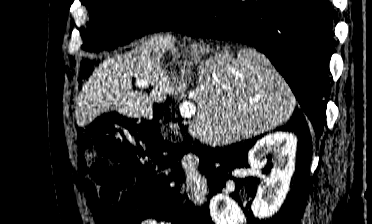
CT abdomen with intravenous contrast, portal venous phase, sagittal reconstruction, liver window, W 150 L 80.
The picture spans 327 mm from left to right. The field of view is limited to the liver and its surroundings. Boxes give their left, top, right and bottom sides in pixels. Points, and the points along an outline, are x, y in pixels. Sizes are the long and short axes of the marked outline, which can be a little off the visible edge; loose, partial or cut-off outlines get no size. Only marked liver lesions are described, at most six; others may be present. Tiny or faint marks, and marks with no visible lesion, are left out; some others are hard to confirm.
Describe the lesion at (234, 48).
Hypoattenuating focal lesion in the right hepatic lobe, subcapsular.
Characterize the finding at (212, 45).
Hypoattenuating focal lesion in the right liver lobe, subcapsular. This plane passes near its edge.
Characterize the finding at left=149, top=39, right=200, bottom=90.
Lobulated hypoattenuating, poorly enhancing lesion mostly in the right hepatic lobe, about 54 by 36 mm overall. It measures about 50 HU against about 95 HU in the liver around it. Its outline is notched, as when neighboring lesions touch.